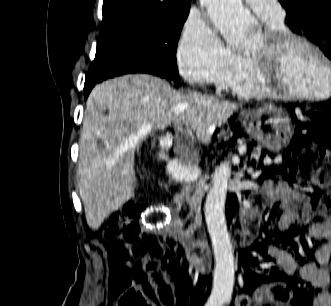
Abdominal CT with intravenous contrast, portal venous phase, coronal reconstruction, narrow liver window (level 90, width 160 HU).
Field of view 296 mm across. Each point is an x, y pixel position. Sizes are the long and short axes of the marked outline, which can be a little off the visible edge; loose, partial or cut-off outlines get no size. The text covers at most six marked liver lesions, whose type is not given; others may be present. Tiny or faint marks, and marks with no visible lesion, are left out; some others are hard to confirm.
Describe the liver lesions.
There are at least four marked areas on this plane; they are parts of at least three liver lesions. (1a) Hypoattenuating part, in the liver, at (183, 153). (1b) Hypoattenuating part in the liver, at (181, 139). (2) 1.1 x 0.8 cm oval hypoattenuating lesion in the right hepatic lobe, at (100, 144). (3) Hypoattenuating lesion, in the right lobe, at (105, 113).
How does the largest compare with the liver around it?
Part 1a is hypoattenuating to the liver parenchyma by about 30 HU (75 versus 105 HU).